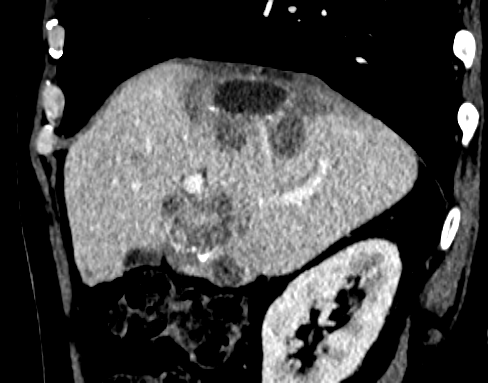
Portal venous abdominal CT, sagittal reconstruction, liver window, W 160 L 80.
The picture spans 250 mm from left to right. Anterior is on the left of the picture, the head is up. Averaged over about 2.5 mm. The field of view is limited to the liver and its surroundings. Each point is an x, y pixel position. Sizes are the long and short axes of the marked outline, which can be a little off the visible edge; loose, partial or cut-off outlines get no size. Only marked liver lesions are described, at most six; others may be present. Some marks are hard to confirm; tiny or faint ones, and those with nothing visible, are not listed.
On this image: Two marked liver lesions are seen on this plane. (1) Hypoattenuating mass, 7.8 x 4.6 cm, mainly in the right lobe, at (236, 103). (2) Lobulated hypoattenuating mass in the right lobe, subcapsular, at (201, 233). Only its margin lies in this plane. Lesion 1 measures about 60 HU against about 105 HU in the liver around it. It is partially enhancing, ranging from about 20 to 90 HU.
Conclusion: Two liver lesions in the right lobe, the largest 7.8 cm on this plane.